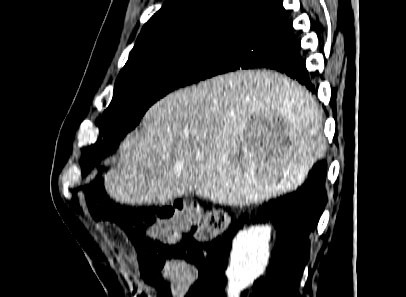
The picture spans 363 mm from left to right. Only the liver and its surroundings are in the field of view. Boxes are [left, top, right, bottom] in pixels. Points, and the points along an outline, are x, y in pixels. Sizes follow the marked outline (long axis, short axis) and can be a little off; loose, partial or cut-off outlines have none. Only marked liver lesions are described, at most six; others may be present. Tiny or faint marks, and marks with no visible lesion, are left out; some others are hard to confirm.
CT abdomen, portal venous phase, sagittal reformatted image, liver window.
Large hypoattenuating mass in the right liver lobe. Its attenuation is about 75 HU; the adjacent liver is about 95 HU. Its outline is notched, as when neighboring lesions touch. Position: (266, 136).